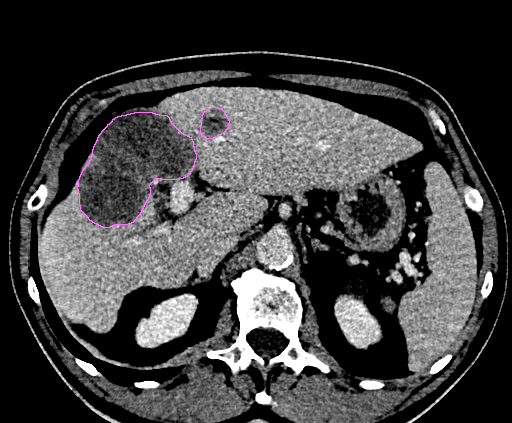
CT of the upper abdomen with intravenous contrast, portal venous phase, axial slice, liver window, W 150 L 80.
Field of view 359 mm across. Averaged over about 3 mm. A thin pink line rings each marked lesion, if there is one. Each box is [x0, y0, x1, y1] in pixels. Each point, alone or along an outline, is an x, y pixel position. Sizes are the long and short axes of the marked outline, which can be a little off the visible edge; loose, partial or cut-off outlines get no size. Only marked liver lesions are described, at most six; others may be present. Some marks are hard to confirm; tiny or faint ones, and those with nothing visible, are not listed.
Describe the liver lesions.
This slice shows two marked areas that join into one lesion outside it. (1a) Poorly enhancing, hypoattenuating part, 91 x 58 mm, mostly in the right hepatic lobe, subcapsular, at (133, 150). (1b) 22 x 19 mm round hypoattenuating, poorly enhancing part mostly in the left hepatic lobe, at (214, 122).
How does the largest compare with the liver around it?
Part 1a measures about 40 HU against about 90 HU in the liver around it.